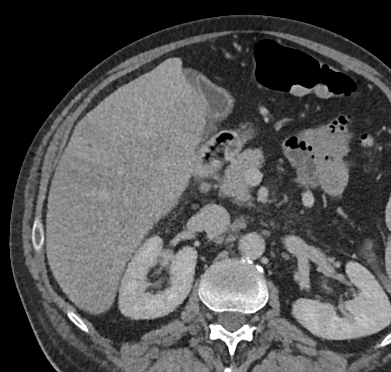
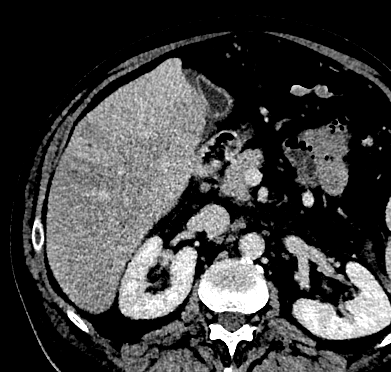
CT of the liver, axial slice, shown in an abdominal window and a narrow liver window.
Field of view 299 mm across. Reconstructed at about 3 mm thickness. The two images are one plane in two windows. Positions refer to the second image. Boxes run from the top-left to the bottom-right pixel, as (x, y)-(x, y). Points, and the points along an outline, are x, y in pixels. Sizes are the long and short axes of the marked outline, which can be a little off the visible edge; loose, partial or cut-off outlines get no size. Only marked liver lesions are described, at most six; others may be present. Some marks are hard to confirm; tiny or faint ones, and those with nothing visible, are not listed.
Description: A slightly hypoattenuating lesion is seen in the right liver lobe. Its attenuation is about 55 HU; the adjacent liver is about 65 HU. It lies at (92, 133).
Summary: Slightly hypoattenuating lesion in the right liver lobe.